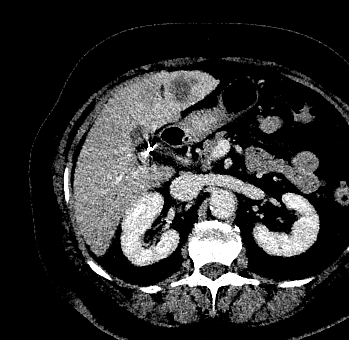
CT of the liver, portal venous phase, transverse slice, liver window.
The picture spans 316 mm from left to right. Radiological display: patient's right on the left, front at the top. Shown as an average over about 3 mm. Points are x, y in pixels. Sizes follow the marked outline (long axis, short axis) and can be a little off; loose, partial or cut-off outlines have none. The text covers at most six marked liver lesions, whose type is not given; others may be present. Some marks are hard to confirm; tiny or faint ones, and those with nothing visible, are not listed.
Description: This slice shows two marked liver lesions. (1) Poorly enhancing, hypoattenuating focal lesion in the left hepatic lobe, at (182, 87). (2) 1.7 x 1.4 cm hypoattenuating lesion in the liver, at (138, 134). Lesion 1 measures about 45 HU against about 85 HU in the liver around it.
IMPRESSION: Two liver lesions on this slice.